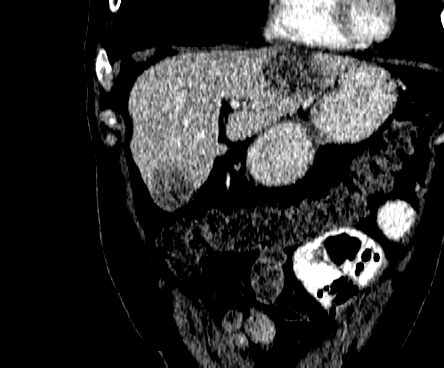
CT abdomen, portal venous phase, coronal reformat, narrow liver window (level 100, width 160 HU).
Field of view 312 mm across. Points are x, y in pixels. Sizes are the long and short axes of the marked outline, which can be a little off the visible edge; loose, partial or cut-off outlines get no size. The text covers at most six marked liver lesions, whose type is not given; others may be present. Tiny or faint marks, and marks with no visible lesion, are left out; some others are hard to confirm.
Findings: This plane shows two marked liver lesions. (1) Round hypoattenuating mass, 4.6 x 4.0 cm, in the left lobe, at (292, 71). (2) Hypoattenuating lesion, 3.2 x 3.1 cm, in the liver, subcapsular, at (171, 187). Lesion 1 measures about 60 HU against about 110 HU in the liver around it.
Impression: Multiple liver lesions, up to 4.6 cm here.